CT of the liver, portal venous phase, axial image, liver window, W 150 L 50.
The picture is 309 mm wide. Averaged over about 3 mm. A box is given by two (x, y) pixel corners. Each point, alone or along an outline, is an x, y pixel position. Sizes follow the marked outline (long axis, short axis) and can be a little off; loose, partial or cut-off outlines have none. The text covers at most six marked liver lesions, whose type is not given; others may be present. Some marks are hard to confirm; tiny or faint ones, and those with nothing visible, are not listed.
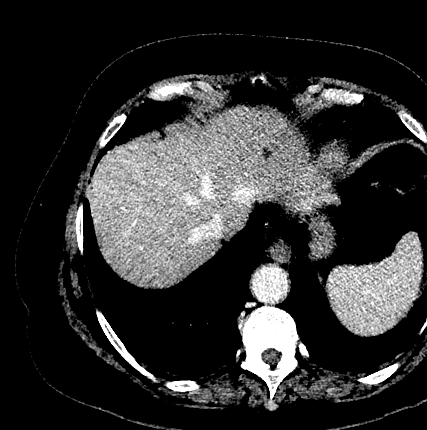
Findings: This slice shows a hypoattenuating lesion in the left hepatic lobe, about 0.7 cm. At this size it is too small to characterize. Its bounding box is (263, 148)-(270, 157).
Summary: Hypoattenuating lesion in the left hepatic lobe, 7 mm on this slice.